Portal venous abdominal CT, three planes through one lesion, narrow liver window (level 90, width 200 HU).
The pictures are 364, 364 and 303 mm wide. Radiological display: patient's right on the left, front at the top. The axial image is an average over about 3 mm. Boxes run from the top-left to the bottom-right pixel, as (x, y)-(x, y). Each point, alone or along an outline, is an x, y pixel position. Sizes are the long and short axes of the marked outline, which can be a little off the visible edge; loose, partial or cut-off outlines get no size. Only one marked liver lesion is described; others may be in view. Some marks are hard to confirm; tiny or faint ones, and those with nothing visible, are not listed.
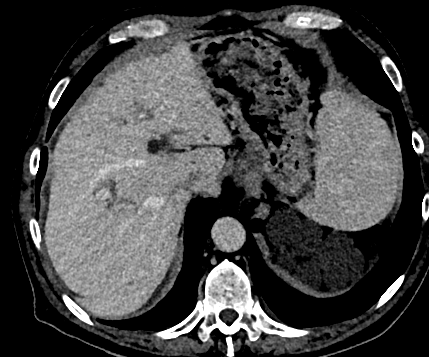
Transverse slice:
This slice shows a hypoattenuating focal lesion in the liver. It is hypoattenuating to the liver parenchyma by about 75 HU (25 versus 100 HU). Position: (163, 143).
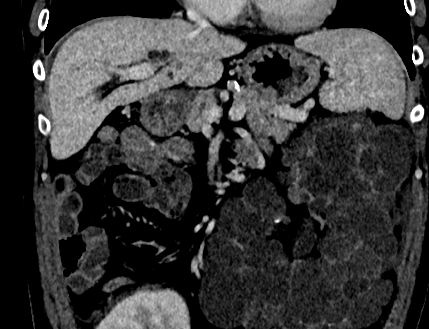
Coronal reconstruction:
22 x 11 mm. Its bounding box is (147, 50)-(172, 62).
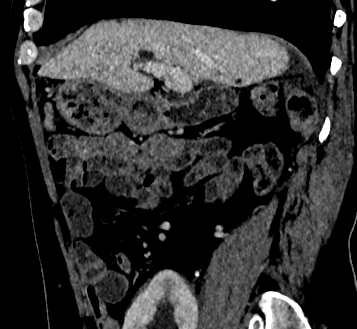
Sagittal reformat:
16 x 10 mm. Location on the image: (137, 50)-(154, 62).
IMPRESSION: Hypoattenuating focal lesion in the liver.